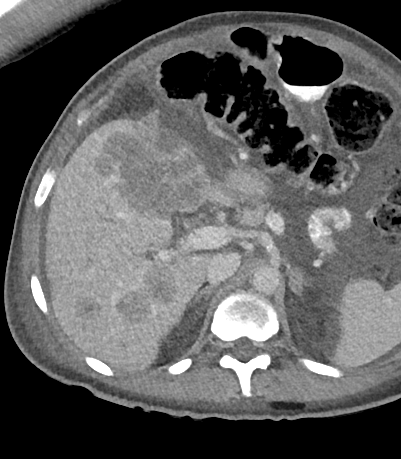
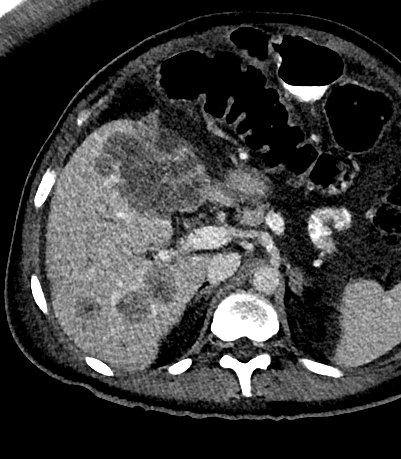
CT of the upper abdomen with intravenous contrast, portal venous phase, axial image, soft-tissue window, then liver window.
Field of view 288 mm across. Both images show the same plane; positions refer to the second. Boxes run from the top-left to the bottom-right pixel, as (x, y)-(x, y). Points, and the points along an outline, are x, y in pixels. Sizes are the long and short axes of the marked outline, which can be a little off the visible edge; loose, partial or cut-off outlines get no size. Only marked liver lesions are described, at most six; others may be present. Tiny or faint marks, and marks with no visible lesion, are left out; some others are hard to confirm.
This slice shows at least three marked liver lesions. (1) Large poorly enhancing, hypoattenuating mass, in the liver, at (158, 177). This slice passes near its lower end. (2) Lobulated hypoattenuating mass lesion in the right lobe, toward the back, 46 by 26 mm overall, outline (155, 268) (163, 270) (172, 279) (176, 290) (173, 299) (166, 303) (153, 302) (150, 305) (149, 314) (145, 319) (141, 321) (130, 322) (125, 320) (116, 307) (117, 303) (121, 298) (131, 292) (144, 291) (146, 289) (146, 275). (3) Round hypoattenuating lesion, 18 by 17 mm, in the right lobe, toward the back, outline (81, 298) (91, 299) (100, 306) (99, 312) (94, 317) (86, 321) (81, 320) (76, 314) (76, 304). Lesion 1 measures about 60 HU against about 105 HU in the liver around it.